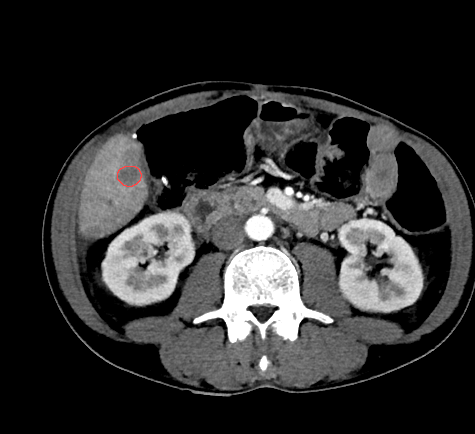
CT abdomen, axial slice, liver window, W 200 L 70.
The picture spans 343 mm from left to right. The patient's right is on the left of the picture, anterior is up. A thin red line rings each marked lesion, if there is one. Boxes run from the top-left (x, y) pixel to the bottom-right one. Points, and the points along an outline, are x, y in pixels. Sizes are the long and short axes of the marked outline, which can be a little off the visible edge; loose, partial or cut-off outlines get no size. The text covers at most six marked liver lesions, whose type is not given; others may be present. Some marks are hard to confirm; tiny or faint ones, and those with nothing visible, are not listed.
Description: There is a hypoattenuating focal lesion in the right lobe, measuring about 17 by 14 mm. It is hypoattenuating to the liver parenchyma by about 25 HU (55 versus 80 HU).
Summary: Hypoattenuating focal lesion in the right lobe, 1.7 cm on this slice.